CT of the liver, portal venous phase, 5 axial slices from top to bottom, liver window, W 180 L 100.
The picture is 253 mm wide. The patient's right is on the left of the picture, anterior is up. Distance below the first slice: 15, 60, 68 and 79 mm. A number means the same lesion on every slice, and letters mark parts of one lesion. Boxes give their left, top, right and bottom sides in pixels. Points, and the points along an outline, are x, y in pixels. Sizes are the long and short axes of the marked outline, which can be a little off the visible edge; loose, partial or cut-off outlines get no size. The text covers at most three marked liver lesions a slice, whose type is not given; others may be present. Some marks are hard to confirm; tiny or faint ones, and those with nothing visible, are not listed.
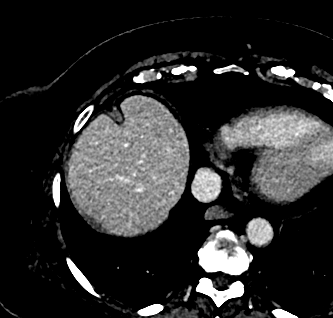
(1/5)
No marked lesion here. Liver attenuation is about 115 HU.
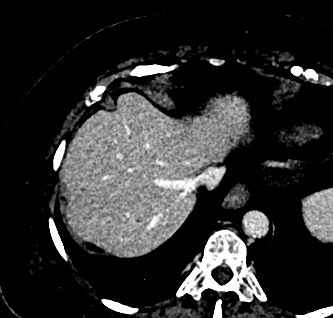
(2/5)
No focal liver lesion is marked on this slice. The liver measures about 115 HU.
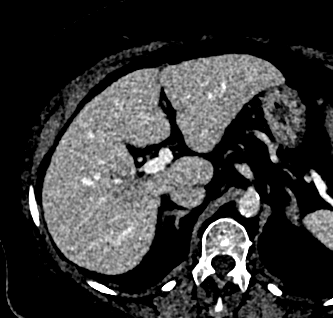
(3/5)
(1) Lobulated hypoattenuating lesion in the right liver lobe. It is hypoattenuating to the liver parenchyma by about 20 HU (90 versus 110 HU). Its outline is notched, as when neighboring lesions touch. Position: (128, 188).
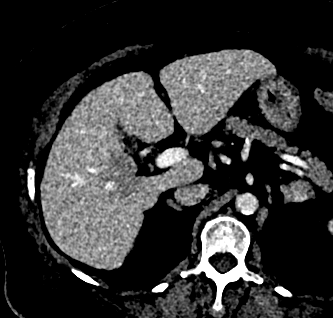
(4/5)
(1) This slice shows an oval hypoattenuating lesion in the right lobe, about 34 x 23 mm. Its attenuation is about 85 HU; the adjacent liver is about 110 HU. Its bounding box is left=106, top=153, right=136, bottom=194.
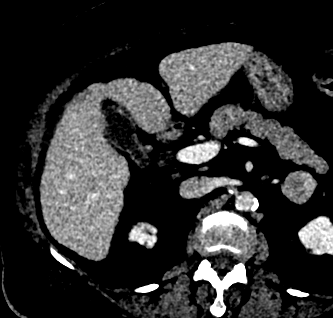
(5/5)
(2) A hypoattenuating lesion is seen in the right liver lobe, anteriorly. It lies at (84, 92).
Impression: The scan holds two marked liver lesions in the right lobe.